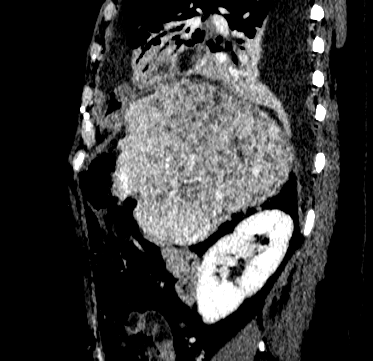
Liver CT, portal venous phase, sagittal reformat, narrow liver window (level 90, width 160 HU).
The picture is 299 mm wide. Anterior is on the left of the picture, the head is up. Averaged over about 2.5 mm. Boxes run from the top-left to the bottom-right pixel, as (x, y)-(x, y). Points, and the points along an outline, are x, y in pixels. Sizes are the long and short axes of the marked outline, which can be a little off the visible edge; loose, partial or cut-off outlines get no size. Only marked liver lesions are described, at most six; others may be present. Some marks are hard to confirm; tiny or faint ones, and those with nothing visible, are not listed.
This plane shows at least three marked areas that join into one lesion outside it. (1a) Large part with heterogeneous contrast enhancement, mainly in the right lobe, at (196, 117). (1b) Hypoattenuating part in the liver, at (189, 190). (1c) Hypoattenuating part, in the right liver lobe, at (220, 153). Part 1a may consist of adjoining lesions.